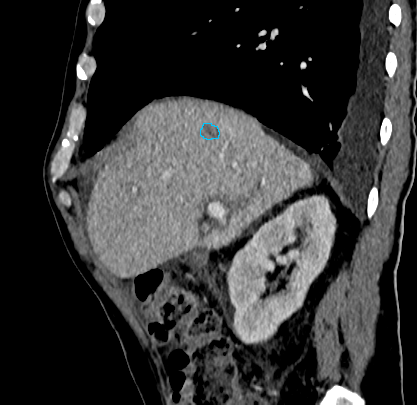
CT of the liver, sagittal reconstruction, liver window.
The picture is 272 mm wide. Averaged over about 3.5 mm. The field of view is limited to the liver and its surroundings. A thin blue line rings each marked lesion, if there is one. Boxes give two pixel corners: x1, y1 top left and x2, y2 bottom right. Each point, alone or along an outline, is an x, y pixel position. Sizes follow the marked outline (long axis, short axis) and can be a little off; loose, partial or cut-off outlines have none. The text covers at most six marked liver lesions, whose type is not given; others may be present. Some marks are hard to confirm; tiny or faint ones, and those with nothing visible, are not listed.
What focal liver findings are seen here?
A hypoattenuating focal lesion is seen in the liver; it measures about 1.2 x 1.0 cm on this plane.
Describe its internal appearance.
It is hypoattenuating to the liver parenchyma by about 30 HU (55 versus 85 HU).